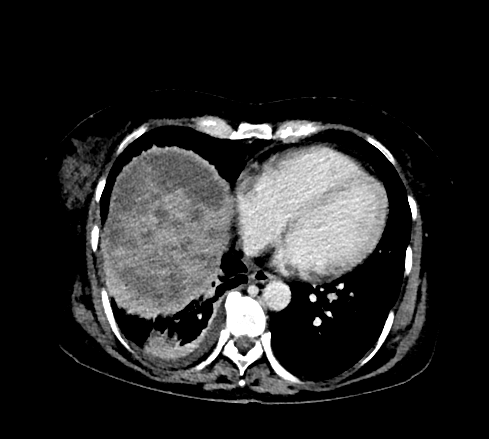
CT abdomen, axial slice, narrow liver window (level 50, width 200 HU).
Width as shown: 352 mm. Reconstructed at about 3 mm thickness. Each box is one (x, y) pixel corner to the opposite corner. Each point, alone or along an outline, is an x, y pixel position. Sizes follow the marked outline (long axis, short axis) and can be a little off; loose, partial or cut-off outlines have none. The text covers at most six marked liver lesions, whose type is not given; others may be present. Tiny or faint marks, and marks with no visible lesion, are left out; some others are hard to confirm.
{"findings": "This slice shows two marked areas that join into one lesion outside it. (1a) Large hypoattenuating part, in the liver, at (162, 278). (1b) Hypoattenuating part in the liver, at (214, 235).", "appearance": "Part 1a measures about 40 HU against about 65 HU in the liver around it. It could be a cluster of lesions or two adjacent lesions that have merged."}